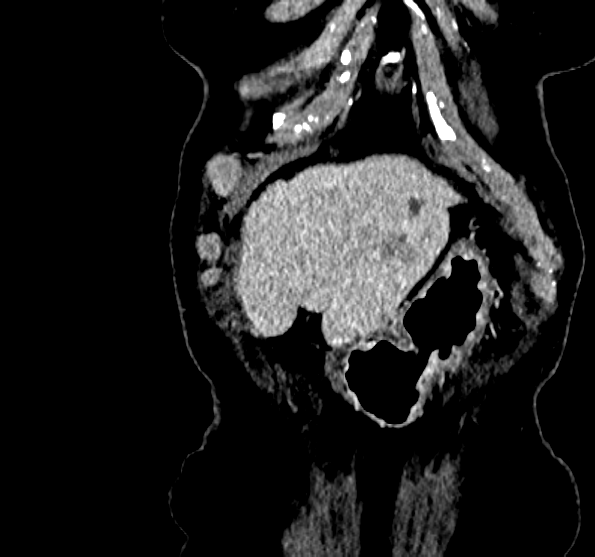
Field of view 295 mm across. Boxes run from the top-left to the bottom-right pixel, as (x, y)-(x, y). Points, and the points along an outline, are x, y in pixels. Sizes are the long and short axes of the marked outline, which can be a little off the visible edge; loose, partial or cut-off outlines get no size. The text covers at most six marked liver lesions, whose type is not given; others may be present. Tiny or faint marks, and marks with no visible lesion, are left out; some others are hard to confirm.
Abdominal CT, portal venous phase, coronal reconstruction, liver window, W 200 L 100.
Findings: Two focal liver lesions are marked on this plane. (1) Hypoattenuating focal lesion, 1.9 x 1.6 cm, in the left hepatic lobe, outline (389, 232) (405, 234) (413, 250) (411, 261) (398, 261) (397, 259) (383, 257) (380, 253) (379, 242). (2) Hypoattenuating lesion, 0.8 x 0.6 cm, in the left liver lobe, outline (410, 200) (420, 200) (421, 202) (420, 209) (416, 213) (413, 213) (410, 209). Lesion 1 is hypoattenuating to the liver parenchyma by about 30 HU (100 versus 130 HU).
Conclusion: Multiple liver lesions in the left lobe, up to 1.9 cm here.